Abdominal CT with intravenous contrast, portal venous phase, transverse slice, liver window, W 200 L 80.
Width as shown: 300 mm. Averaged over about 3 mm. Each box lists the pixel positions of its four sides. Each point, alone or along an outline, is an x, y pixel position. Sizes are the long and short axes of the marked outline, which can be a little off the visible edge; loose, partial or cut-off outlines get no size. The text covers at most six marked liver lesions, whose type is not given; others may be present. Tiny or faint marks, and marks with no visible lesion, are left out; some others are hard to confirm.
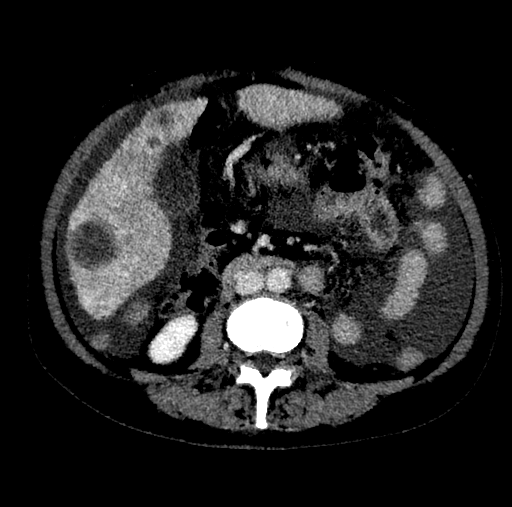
Findings: Three focal liver lesions are marked on this slice. (1) 30 by 29 mm round hypoattenuating lesion in the right hepatic lobe, outline (89, 221) (105, 223) (112, 231) (118, 245) (118, 253) (115, 258) (106, 264) (94, 268) (86, 268) (75, 262) (69, 249) (69, 239) (73, 230) (79, 225). (2) Poorly enhancing, hypoattenuating focal lesion in the liver, at (166, 119). (3) 7 mm hypoattenuating lesion in the liver, outline (152, 137) (156, 137) (159, 140) (157, 146) (151, 147) (148, 144) (148, 140). At this size, lesion 3 is too small to characterize. Lesion 1 measures about 30 HU against about 100 HU in the liver around it.
Summary: Three liver lesions on this slice. All are hypoattenuating to the liver.